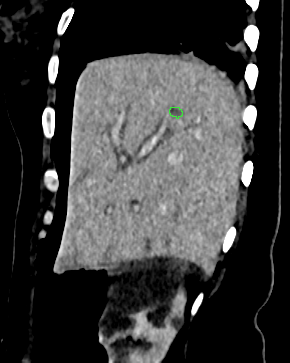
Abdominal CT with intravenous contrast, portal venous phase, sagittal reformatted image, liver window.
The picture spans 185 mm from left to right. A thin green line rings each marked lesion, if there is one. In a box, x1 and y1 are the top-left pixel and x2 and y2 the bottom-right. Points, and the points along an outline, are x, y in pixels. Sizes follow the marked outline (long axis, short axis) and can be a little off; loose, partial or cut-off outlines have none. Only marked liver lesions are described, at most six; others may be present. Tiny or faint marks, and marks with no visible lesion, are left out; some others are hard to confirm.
FINDINGS: This plane shows a hypoattenuating focal lesion in the right liver lobe, about 8 x 5 mm. At this size it is too small to characterize.
Summary: Hypoattenuating focal lesion, 8 mm, in the right liver lobe.